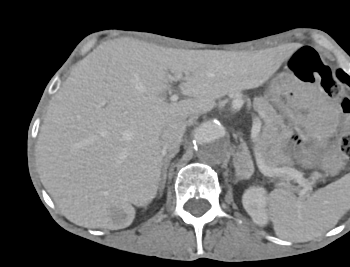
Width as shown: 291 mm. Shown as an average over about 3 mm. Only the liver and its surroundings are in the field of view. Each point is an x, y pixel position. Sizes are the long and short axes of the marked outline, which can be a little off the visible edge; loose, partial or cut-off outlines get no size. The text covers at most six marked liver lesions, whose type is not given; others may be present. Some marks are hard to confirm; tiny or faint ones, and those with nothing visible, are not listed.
CT of the liver, axial image, soft-tissue window.
Description: This slice shows a hypoattenuating focal lesion in the right hepatic lobe, toward the back, about 17 by 14 mm. It measures about 60 HU against about 95 HU in the liver around it.
IMPRESSION: Hypoattenuating focal lesion in the right hepatic lobe, 1.7 cm on this slice.